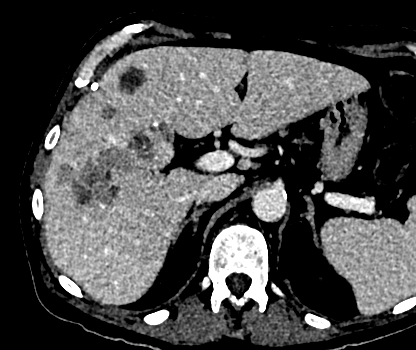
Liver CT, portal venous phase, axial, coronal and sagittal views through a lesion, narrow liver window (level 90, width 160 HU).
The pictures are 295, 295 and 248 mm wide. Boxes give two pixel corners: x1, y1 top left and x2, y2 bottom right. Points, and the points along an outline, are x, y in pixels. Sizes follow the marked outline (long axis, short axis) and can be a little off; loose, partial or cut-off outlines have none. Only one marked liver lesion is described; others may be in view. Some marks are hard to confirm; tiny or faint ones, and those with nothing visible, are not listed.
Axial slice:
There is a poorly enhancing, hypoattenuating focal lesion in the liver, measuring about 20 x 16 mm. It measures about 40 HU against about 110 HU in the liver around it. Position: x1=119 y1=67 x2=145 y2=93.
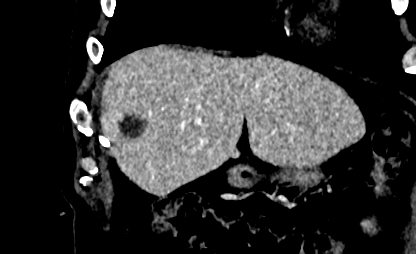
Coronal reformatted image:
20 x 18 mm. Position: x1=119 y1=114 x2=145 y2=137.
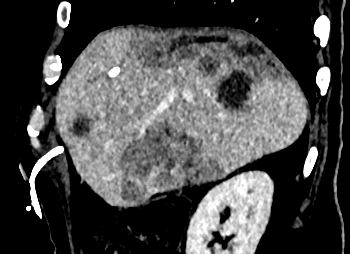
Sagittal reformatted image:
16 x 14 mm. It lies within x1=70 y1=116 x2=91 y2=136.
IMPRESSION: The lesion spans 19 mm transverse, 19 mm anteroposterior and 17 mm craniocaudal, volume about 3.1 mL.